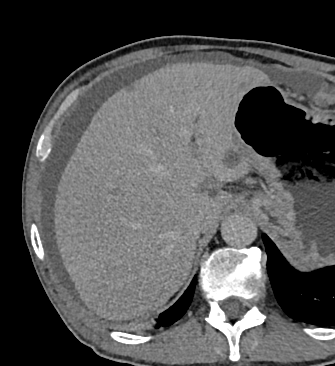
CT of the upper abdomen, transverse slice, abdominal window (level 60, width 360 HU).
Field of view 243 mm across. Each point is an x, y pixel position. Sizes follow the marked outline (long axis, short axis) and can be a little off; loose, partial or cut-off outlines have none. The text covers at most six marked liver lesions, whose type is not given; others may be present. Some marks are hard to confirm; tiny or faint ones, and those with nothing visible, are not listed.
FINDINGS: This slice shows four marked liver lesions. (1) 17 by 14 mm hypoattenuating lesion in the liver, at (209, 186). (2) 15 by 14 mm round hypoattenuating lesion in the left liver lobe, at (231, 158). (3) 7 by 5 mm hypoattenuating lesion in the liver, at (130, 87). (4) Hypoattenuating lesion in the left lobe, at (243, 85). At this size, lesion 3 is too small to characterize. Lesion 1 is hypoattenuating to the liver parenchyma by about 35 HU (40 versus 75 HU).
Summary: Four liver lesions, the largest 1.7 cm on this slice. All are hypoattenuating to the liver.